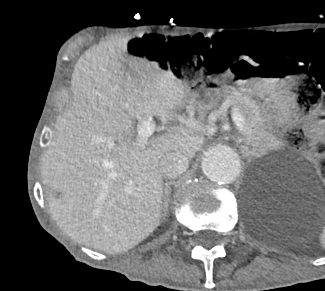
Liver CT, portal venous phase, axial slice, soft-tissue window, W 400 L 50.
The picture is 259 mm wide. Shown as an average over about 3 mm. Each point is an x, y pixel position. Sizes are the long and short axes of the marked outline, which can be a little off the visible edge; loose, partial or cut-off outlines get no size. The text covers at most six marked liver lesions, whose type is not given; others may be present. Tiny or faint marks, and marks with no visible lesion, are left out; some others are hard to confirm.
A hypoattenuating focal lesion is seen in the right hepatic lobe, toward the back; it measures about 8 x 6 mm on this slice. It is too small to characterize. Location on the image: (58, 195).